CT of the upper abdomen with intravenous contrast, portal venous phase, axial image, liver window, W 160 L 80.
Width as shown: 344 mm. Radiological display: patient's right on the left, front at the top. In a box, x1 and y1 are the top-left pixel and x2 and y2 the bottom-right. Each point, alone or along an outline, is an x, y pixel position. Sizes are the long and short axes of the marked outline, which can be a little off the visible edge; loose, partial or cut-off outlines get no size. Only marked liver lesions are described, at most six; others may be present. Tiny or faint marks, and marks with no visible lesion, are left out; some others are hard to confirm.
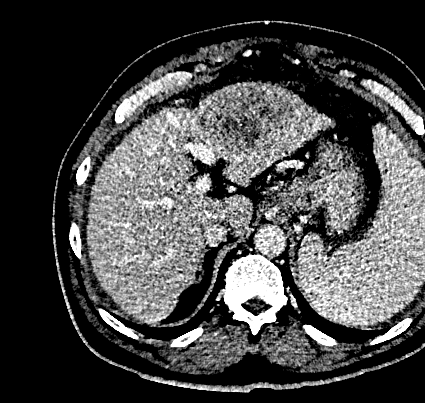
There is an oval hypoattenuating lesion in the left hepatic lobe, measuring about 78 x 56 mm. It is hypoattenuating to the liver parenchyma by about 25 HU (75 versus 100 HU). It is partially enhancing, ranging from about 35 to 105 HU. Position: x1=199 y1=82 x2=293 y2=152.